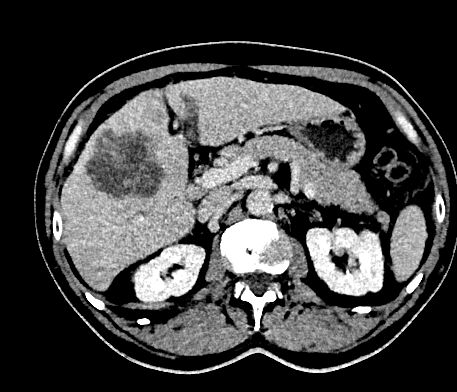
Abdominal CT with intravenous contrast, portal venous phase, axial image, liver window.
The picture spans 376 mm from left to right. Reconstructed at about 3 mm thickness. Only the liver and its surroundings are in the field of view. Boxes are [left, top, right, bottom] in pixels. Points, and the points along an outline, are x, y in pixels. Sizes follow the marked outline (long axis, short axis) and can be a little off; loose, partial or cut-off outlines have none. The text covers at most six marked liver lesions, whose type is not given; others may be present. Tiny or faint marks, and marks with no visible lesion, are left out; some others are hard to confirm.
Findings: This slice shows a large poorly enhancing, hypoattenuating mass in the right liver lobe. This slice passes near its lower end. It is hypoattenuating to the liver parenchyma by about 55 HU (35 versus 90 HU). Position: (125, 164).
Impression: Large poorly enhancing, hypoattenuating mass in the right liver lobe on this slice.